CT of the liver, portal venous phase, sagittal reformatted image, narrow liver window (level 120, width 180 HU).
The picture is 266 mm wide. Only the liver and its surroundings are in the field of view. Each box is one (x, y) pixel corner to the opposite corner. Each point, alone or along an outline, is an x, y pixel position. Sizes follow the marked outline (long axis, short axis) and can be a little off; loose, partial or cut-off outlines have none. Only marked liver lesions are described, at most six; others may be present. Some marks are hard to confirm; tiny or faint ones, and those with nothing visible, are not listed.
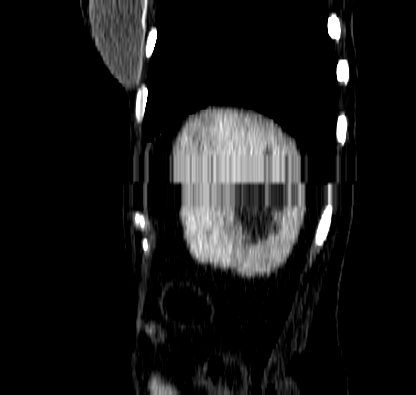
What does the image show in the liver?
Two marked liver lesions are seen on this plane. (1) Lobulated hypoattenuating lesion in the right hepatic lobe, at (255, 208). (2) Hypoattenuating focal lesion, in the right hepatic lobe, posteriorly, at (266, 152).
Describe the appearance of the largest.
Lesion 1 measures about 60 HU against about 150 HU in the liver around it. It enhances unevenly, from about 45 to 105 HU. It may consist of adjoining lesions.